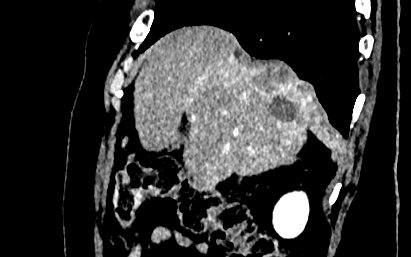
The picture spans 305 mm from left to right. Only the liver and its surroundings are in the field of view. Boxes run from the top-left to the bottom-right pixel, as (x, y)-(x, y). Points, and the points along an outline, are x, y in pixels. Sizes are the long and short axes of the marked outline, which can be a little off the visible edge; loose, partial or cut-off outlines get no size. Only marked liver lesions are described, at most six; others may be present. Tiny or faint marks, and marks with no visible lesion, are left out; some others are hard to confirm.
CT abdomen, sagittal reformat, liver window, W 180 L 50.
{"findings": "This plane shows three marked areas, which belong to two liver lesions. (1) Faintly hypoattenuating lesion in the right hepatic lobe, at (212, 99). (2a) Hypoattenuating part, 28 by 22 mm, in the right liver lobe, subcapsular, within (253, 61)-(289, 91). (2b) Hypoattenuating part, 22 by 18 mm, in the right lobe, within (270, 96)-(296, 120).", "appearance": "Lesion 1's attenuation is about 60 HU; the adjacent liver is about 75 HU.", "impression": "Multiple liver lesions in the right lobe. All are hypoattenuating to the liver."}